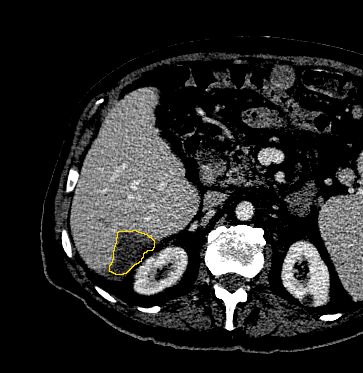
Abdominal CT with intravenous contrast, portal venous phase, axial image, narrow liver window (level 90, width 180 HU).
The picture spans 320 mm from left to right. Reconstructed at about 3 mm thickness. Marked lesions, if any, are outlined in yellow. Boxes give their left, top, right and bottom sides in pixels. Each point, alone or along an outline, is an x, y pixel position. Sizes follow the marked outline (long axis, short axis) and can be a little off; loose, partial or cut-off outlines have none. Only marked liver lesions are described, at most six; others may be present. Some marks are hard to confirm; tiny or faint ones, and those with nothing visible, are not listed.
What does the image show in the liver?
There is a hypoattenuating mass in the right lobe, toward the back, subcapsular, measuring about 46 by 31 mm.
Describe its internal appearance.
It is hypoattenuating to the liver parenchyma by about 65 HU (30 versus 95 HU).